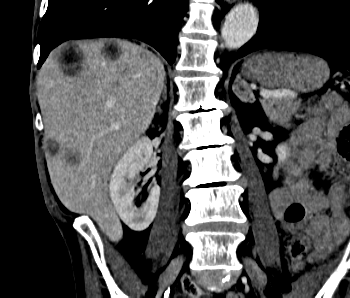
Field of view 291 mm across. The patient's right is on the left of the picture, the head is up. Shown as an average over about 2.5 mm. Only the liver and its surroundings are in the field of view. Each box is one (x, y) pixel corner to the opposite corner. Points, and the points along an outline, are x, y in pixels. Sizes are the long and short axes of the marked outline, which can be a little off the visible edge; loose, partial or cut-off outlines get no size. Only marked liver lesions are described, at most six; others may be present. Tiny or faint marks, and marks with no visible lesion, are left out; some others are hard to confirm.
CT abdomen, coronal reformat, liver window, W 150 L 90.
{"findings": "This plane shows four marked areas, which belong to three liver lesions. (1) Hypoattenuating lesion, 29 x 25 mm, in the right hepatic lobe, subcapsular, within (54, 43) to (84, 76). (2) 17 x 16 mm rounded hypoattenuating lesion in the right hepatic lobe, within (102, 41) to (120, 59). (3a) Hypoattenuating part in the right lobe, at (52, 147). Only its margin lies in this plane. (3b) Round hypoattenuating part in the right lobe, at (73, 158). Only its margin lies in this plane.", "appearance": "Lesion 1's attenuation is about 50 HU; the adjacent liver is about 90 HU.", "impression": "Multiple liver lesions in the right lobe, up to 2.9 cm here. All are hypoattenuating to the liver."}